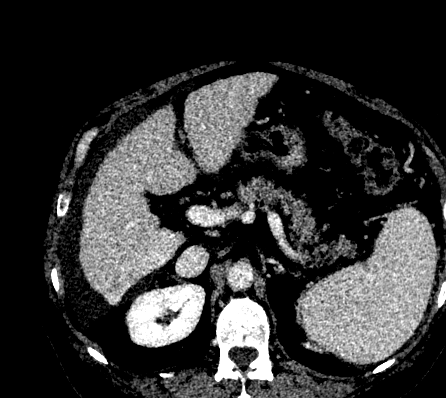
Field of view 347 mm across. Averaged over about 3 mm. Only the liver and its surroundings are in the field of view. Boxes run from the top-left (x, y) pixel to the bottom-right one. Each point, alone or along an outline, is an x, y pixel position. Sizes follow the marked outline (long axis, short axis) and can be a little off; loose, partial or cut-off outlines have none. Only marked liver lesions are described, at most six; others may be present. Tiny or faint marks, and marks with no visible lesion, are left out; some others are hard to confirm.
CT abdomen, portal venous phase, axial slice, liver window.
Hypoattenuating lesion in the right hepatic lobe, toward the back. It is larger on the slices above. Position: (116, 285).